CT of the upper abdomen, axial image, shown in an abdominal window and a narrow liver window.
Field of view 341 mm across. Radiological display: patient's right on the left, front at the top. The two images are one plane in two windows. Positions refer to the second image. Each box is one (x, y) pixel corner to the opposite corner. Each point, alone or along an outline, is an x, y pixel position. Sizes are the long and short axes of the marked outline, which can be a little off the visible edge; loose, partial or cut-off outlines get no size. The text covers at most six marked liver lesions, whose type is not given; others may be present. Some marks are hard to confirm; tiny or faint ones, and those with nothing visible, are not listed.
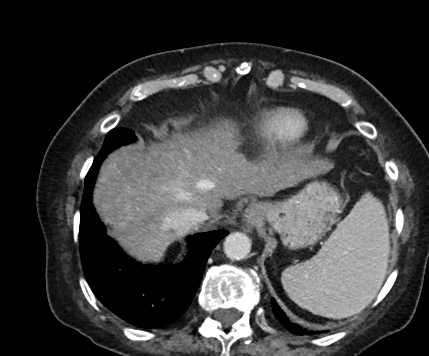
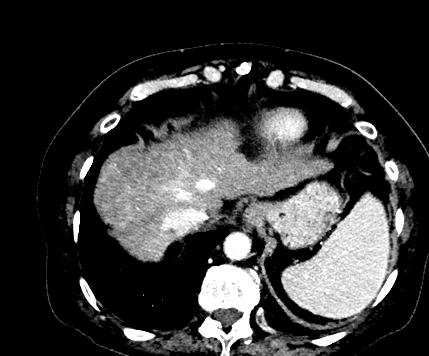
This slice shows a hypoattenuating lesion in the liver, about 0.4 cm. It is too small to characterize. Its bounding box is (170, 229) to (174, 233).